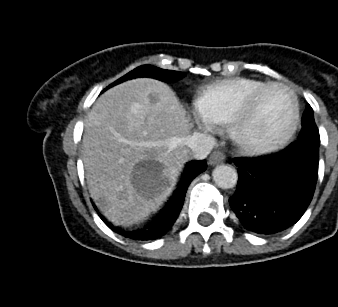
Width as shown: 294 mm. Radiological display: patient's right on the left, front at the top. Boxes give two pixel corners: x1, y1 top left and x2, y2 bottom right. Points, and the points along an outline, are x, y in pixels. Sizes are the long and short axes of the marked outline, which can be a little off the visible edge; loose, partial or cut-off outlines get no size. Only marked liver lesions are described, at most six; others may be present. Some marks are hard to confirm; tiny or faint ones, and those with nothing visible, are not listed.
Liver CT, portal venous phase, axial slice, soft-tissue window.
On this image: At least three marked liver lesions are seen on this slice. (1) Rounded hypoattenuating, poorly enhancing mass, 39 x 36 mm, mostly in the right hepatic lobe, within x1=130 y1=155 x2=170 y2=199. (2) Rounded poorly enhancing, hypoattenuating lesion, 10 x 9 mm, in the liver, within x1=148 y1=93 x2=158 y2=103. (3) Poorly enhancing, hypoattenuating lesion, 10 x 9 mm, in the right lobe, posteriorly, abutting the liver capsule, within x1=97 y1=197 x2=108 y2=206. Lesion 1's attenuation is about 35 HU; the adjacent liver is about 85 HU.
IMPRESSION: Multiple liver lesions, up to 3.9 cm here. All are hypoattenuating to the liver.